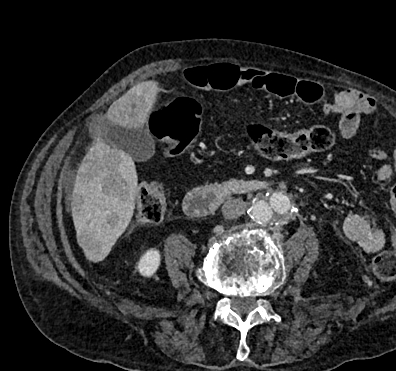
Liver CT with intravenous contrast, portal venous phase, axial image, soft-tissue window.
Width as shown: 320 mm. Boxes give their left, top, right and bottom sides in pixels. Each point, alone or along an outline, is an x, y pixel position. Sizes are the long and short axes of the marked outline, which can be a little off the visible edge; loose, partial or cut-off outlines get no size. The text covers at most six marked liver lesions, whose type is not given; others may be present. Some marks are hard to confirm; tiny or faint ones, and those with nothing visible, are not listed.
FINDINGS: This slice shows at least four marked areas, which belong to at least two liver lesions. (1a) Lobulated hypoattenuating part in the right liver lobe, at (102, 165). This slice passes near its lower end. (1b) Hypoattenuating part, in the liver, subcapsular, at (130, 111). It is larger on the slices above. (1c) Hypoattenuating part in the right liver lobe, abutting the liver capsule, at (91, 246). It is larger on the slices above. (2) 12 by 11 mm hypoattenuating lesion in the right liver lobe, within left=106, top=213, right=119, bottom=226. Part 1a is hypoattenuating to the liver parenchyma by about 25 HU (75 versus 100 HU). Its outline is notched, as when neighboring lesions touch.
Impression: Multiple liver lesions. All are hypoattenuating to the liver.